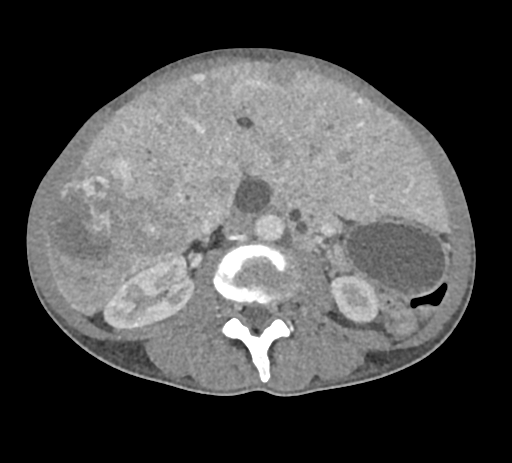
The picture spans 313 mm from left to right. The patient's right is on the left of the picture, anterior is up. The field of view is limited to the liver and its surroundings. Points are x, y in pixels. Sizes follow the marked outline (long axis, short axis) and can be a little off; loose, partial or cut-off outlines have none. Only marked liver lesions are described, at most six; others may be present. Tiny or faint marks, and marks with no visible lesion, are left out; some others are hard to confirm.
Portal venous CT of the liver, axial slice, abdominal window (level 50, width 400 HU).
- Findings: At least six marked liver lesions are seen on this slice. (1) Hypoattenuating lesion, 86 by 52 mm, in the right liver lobe, at (89, 221). (2) Hypoattenuating lesion, in the liver, at (277, 146). It is larger on the slices below. (3) Round hypoattenuating lesion, 16 by 13 mm, in the left liver lobe, at (279, 73). (4) Hypoattenuating lesion, 13 by 11 mm, in the liver, at (219, 186). (5) Hypoattenuating lesion in the right hepatic lobe, at (84, 282). This slice passes near its upper end. (6) Hypoattenuating lesion, in the left lobe, at (343, 156).
- Appearance: Lesion 1 is hypoattenuating to the liver parenchyma by about 25 HU (75 versus 100 HU). It is partially enhancing, ranging from about 35 to 120 HU.
- Impression: Multiple liver lesions in both lobes, up to 8.6 cm here. All are hypoattenuating to the liver.